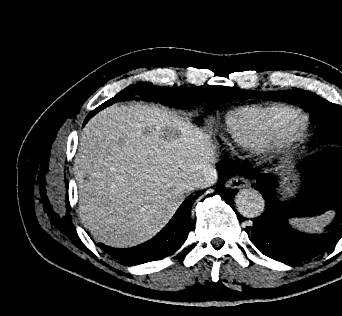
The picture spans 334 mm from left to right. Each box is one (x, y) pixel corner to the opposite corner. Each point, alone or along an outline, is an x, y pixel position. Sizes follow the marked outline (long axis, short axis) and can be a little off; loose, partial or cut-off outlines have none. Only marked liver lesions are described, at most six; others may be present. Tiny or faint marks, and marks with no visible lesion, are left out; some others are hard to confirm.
Liver CT, portal venous phase, transverse slice, liver window.
- Findings: Three focal liver lesions are marked on this slice. (1) Hypoattenuating focal lesion, 20 by 16 mm, in the liver, outline 167,125 176,126 180,130 180,136 171,141 164,140 161,137 161,130 162,128. (2) Hypoattenuating lesion in the liver, at (147, 131). (3) Hypoattenuating lesion, 7 mm, in the right lobe, outline 85,175 89,176 88,180 84,180 83,177. Lesion 3 is too small to characterize.
- Appearance: Lesion 1 measures about 75 HU against about 95 HU in the liver around it.
- Impression: Three liver lesions, the largest 2.0 cm on this slice. All are hypoattenuating to the liver.